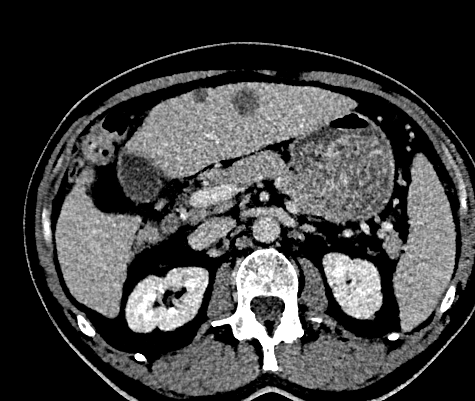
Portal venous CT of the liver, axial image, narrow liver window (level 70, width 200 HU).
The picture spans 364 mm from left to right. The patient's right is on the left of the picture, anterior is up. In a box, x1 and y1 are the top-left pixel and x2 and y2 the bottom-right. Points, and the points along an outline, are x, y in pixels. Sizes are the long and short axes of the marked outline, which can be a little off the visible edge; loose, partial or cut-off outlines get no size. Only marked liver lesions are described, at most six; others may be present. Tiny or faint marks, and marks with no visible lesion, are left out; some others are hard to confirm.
FINDINGS: Two focal liver lesions are marked on this slice. (1) Round poorly enhancing, hypoattenuating focal lesion, 2.2 x 2.1 cm, in the left lobe, outline 244,87 253,89 258,95 257,107 253,112 246,115 240,114 232,102 235,93. (2) 1.1 x 1.0 cm rounded hypoattenuating lesion in the liver, abutting the liver capsule, outline 198,90 205,91 207,95 205,100 202,102 198,102 194,99 194,93. Lesion 1 measures about 40 HU against about 90 HU in the liver around it.
Summary: Multiple liver lesions, up to 2.2 cm here.